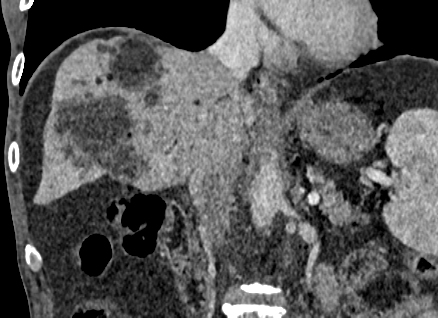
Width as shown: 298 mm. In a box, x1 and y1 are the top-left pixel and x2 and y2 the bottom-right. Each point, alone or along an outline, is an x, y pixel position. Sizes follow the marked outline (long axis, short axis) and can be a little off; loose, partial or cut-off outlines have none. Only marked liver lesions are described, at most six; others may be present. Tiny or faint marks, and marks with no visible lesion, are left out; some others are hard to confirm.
Portal venous liver CT, coronal reformat, liver window, W 200 L 80.
This plane shows two marked liver lesions. (1) Large hypoattenuating mass in the right liver lobe, at (101, 132). (2) Hypoattenuating lesion, 57 by 36 mm, in the right liver lobe, outline 127,37 144,38 155,47 159,54 163,71 157,81 160,96 154,105 147,105 144,101 144,94 140,90 126,90 120,87 109,71 108,56 102,55 97,50 98,44 112,46 116,41. Lesion 1 measures about 45 HU against about 95 HU in the liver around it. It enhances only in part, measuring from about 25 to 80 HU.